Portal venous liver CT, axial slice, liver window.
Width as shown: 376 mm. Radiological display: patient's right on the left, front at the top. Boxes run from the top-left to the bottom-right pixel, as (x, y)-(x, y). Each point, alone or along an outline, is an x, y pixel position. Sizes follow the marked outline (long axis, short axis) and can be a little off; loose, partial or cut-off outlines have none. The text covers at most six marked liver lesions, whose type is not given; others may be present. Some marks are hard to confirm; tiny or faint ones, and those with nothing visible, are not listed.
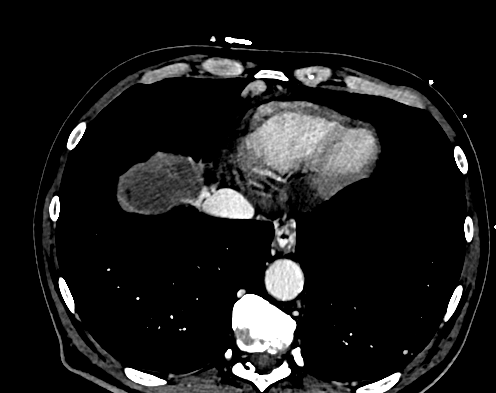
Description: Poorly enhancing, hypoattenuating lesion in the liver. This slice passes near its upper end. Its attenuation is about 40 HU; the adjacent liver is about 100 HU. Location on the image: (156, 188).
Impression: Poorly enhancing, hypoattenuating lesion in the liver on this slice.